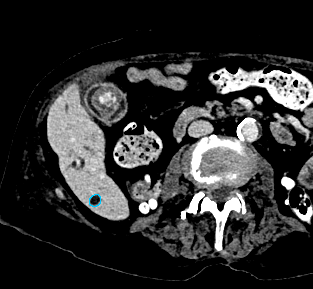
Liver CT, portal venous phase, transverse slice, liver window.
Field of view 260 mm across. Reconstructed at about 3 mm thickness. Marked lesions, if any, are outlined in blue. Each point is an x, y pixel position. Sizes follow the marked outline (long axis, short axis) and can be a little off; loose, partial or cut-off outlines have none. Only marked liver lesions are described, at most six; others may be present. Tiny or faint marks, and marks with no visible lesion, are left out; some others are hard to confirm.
There is a hypoattenuating lesion in the right liver lobe, toward the back, measuring about 10 x 8 mm. Its attenuation is about 0 HU; the adjacent liver is about 100 HU. It is well defined.